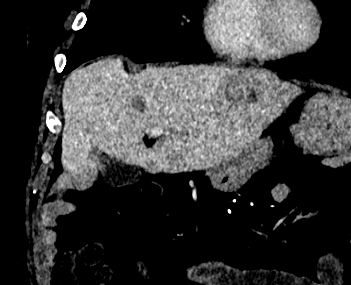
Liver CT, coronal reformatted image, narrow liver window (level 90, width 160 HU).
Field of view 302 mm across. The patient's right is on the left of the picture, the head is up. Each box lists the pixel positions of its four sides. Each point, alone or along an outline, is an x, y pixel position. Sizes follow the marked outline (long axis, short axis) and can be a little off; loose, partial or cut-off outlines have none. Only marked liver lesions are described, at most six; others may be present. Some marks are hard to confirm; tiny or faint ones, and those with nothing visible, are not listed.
{"findings": "This plane shows at least two marked liver lesions. (1) Mildly hypoattenuating mass lesion, in the left liver lobe, at (243, 89). Only its margin lies in this plane. (2) 1.5 x 1.3 cm hypoattenuating lesion in the liver, within left=130, top=95, right=145, bottom=111.", "appearance": "Lesion 1 is hypoattenuating to the liver parenchyma by about 15 HU (85 versus 100 HU).", "impression": "Multiple liver lesions."}